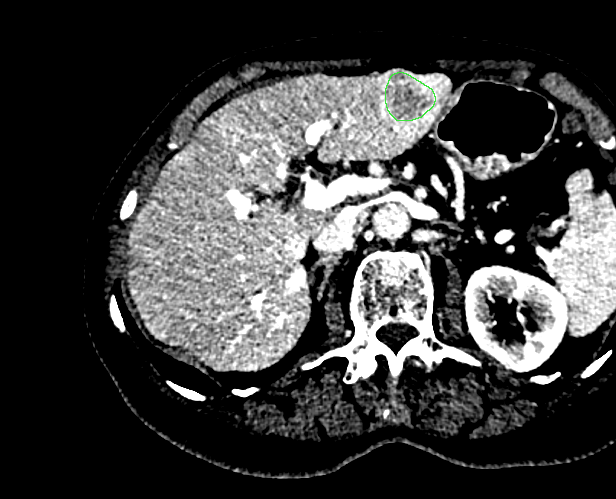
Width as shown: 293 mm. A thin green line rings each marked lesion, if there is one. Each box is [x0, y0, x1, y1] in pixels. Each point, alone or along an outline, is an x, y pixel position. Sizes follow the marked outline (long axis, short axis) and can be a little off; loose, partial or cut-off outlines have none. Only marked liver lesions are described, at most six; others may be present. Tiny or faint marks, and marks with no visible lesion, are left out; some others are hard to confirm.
Abdominal CT, axial image, narrow liver window (level 120, width 200 HU).
Findings: This slice shows a round hypoattenuating lesion in the left lobe, about 2.4 x 2.1 cm. It measures about 135 HU against about 155 HU in the liver around it. Its attenuation is heterogeneous, from about 100 to 185 HU.
Impression: Round hypoattenuating lesion, 2.4 cm, in the left lobe.